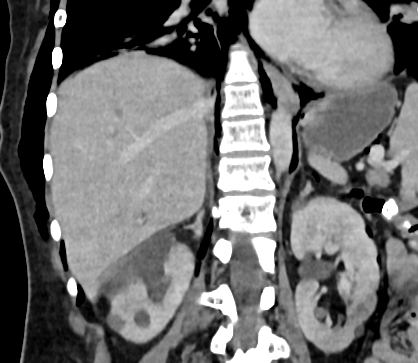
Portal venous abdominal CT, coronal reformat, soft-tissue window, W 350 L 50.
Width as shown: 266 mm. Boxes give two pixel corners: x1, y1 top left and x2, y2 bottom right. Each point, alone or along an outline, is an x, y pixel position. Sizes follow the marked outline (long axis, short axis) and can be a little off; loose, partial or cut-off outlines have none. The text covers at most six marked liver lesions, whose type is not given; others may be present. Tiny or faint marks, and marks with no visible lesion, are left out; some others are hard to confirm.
On this image: A hypoattenuating lesion is seen in the right lobe; it measures about 6 mm on this plane. At this size it is too small to characterize. Its edge follows 116,108 121,108 122,110 122,115 119,117 114,111.
Conclusion: Hypoattenuating lesion in the right lobe, up to 6 mm here.